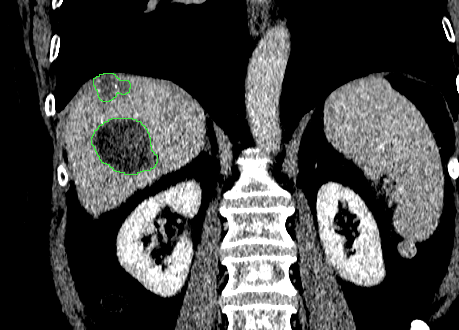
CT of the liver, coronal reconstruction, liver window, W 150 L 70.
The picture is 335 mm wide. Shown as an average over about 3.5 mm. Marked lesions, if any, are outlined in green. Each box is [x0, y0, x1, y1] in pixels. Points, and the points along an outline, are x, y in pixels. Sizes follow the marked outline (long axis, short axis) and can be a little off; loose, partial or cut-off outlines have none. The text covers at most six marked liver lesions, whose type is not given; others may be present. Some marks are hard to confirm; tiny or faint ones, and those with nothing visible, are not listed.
Description: Two focal liver lesions are marked on this plane. (1) 50 by 39 mm hypoattenuating lesion in the right liver lobe, at (123, 143). (2) 27 by 20 mm hypoattenuating lesion in the right lobe, subcapsular, at (108, 85). Lesion 1 measures about 25 HU against about 80 HU in the liver around it. It is well circumscribed.
Summary: Two liver lesions in the right lobe, the largest 5.0 cm on this plane.